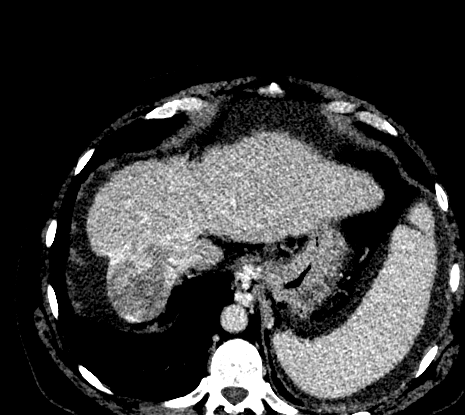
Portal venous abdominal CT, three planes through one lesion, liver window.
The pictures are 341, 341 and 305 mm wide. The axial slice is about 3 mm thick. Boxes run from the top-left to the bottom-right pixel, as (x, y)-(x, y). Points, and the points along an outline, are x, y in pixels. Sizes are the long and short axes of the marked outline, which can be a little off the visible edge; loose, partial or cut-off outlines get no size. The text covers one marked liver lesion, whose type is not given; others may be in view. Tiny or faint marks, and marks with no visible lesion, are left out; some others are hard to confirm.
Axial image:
Hypoattenuating mass lesion mostly in the right hepatic lobe, subcapsular, about 58 by 44 mm. It measures about 80 HU against about 115 HU in the liver around it. Its outline runs through (149, 247) (159, 248) (166, 256) (168, 264) (166, 280) (167, 289) (165, 297) (162, 301) (162, 306) (155, 315) (144, 322) (132, 322) (124, 318) (117, 311) (115, 302) (110, 298) (107, 291) (108, 278) (112, 268) (116, 264) (126, 260) (133, 260) (141, 252).
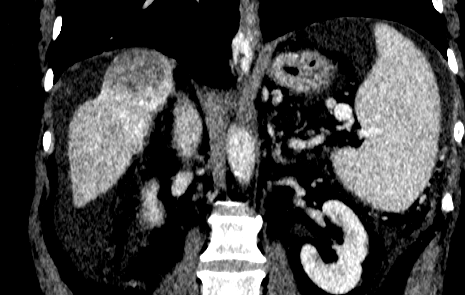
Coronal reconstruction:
50 by 41 mm. Its outline runs through (128, 48) (145, 48) (153, 50) (154, 52) (160, 54) (166, 65) (167, 72) (167, 77) (162, 87) (162, 94) (149, 94) (148, 98) (130, 98) (129, 100) (119, 102) (113, 100) (105, 92) (104, 78) (111, 61) (119, 50).
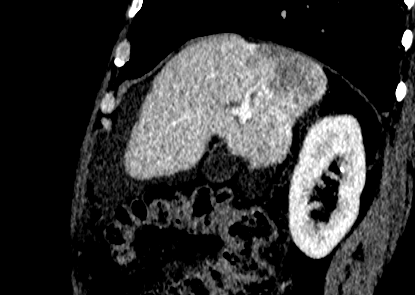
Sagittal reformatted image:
Position: (283, 69).
Summary: Hypoattenuating mass lesion mostly in the right hepatic lobe.